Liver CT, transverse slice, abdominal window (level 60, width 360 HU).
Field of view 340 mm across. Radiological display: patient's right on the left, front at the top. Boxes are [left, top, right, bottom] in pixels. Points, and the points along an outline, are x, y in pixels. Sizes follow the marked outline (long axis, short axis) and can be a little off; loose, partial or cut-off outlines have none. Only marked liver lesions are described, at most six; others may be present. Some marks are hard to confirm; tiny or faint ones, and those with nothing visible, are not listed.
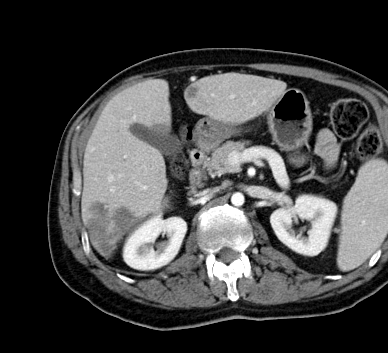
{"findings": "Three marked liver lesions are seen on this slice. (1) Hypoattenuating mass lesion in the right lobe, at (104, 227). It is larger on the slices above. (2) 10 x 7 mm ovoid hypoattenuating lesion in the left lobe, within [187, 88, 196, 97]. (3) Hypoattenuating focal lesion in the liver, at (159, 127).", "appearance": "Lesion 1 is hypoattenuating to the liver parenchyma by about 65 HU (60 versus 125 HU). It may consist of adjoining lesions.", "impression": "Multiple liver lesions in both lobes. All are hypoattenuating to the liver."}